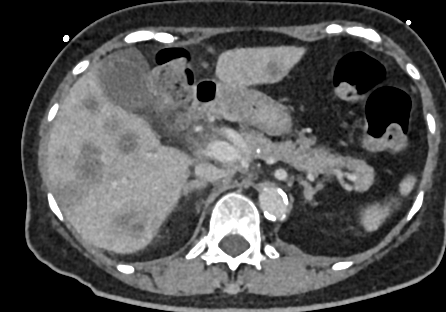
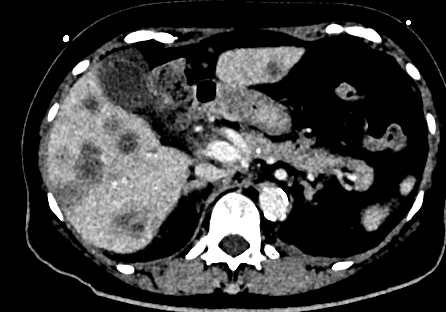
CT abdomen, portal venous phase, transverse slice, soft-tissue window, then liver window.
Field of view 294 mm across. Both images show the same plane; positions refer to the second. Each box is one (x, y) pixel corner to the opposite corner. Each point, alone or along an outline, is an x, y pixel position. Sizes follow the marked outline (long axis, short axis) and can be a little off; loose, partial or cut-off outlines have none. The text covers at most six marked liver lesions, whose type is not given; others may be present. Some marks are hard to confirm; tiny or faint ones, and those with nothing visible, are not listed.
Description: This slice shows five marked liver lesions. (1) Lobulated hypoattenuating mass lesion, in the right hepatic lobe, at (87, 168). (2) Hypoattenuating focal lesion, in the right hepatic lobe, posteriorly, at (133, 221). This slice passes near its lower end. (3) 29 x 16 mm hypoattenuating lesion in the right hepatic lobe, within (103, 115) to (139, 153). (4) 14 x 12 mm rounded hypoattenuating lesion in the right liver lobe, anteriorly, within (81, 95) to (101, 114). (5) Poorly enhancing, hypoattenuating focal lesion, 12 x 11 mm, in the left hepatic lobe, subcapsular, within (266, 62) to (282, 79). Lesion 1's attenuation is about 60 HU; the adjacent liver is about 100 HU. It is partially enhancing, ranging from about 30 to 85 HU. Its outline is notched, as when neighboring lesions touch.
Impression: Five liver lesions in both lobes on this slice. All are hypoattenuating to the liver.